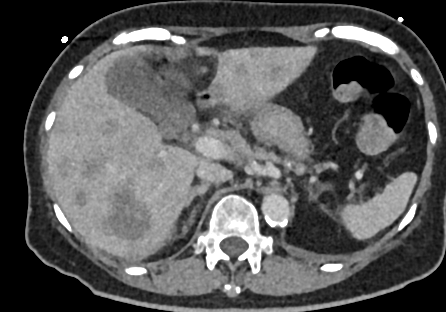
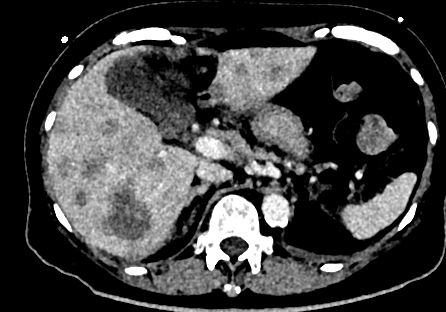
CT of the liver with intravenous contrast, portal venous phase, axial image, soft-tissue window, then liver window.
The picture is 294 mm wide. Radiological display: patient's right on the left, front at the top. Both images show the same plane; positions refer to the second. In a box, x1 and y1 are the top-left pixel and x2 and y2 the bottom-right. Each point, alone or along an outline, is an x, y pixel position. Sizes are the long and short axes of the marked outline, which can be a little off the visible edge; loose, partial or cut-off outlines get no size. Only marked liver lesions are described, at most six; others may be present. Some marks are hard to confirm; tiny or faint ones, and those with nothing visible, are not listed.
- Findings: This slice shows at least eight marked areas, which belong to at least seven liver lesions. (1) Lobulated poorly enhancing, hypoattenuating lesion in the right lobe, posteriorly, at (129, 219). (2a) Hypoattenuating part, in the right lobe, at (90, 162). (3) Hypoattenuating focal lesion in the liver, at (252, 106). It is larger on the slices above. (4) Rounded hypoattenuating focal lesion in the right liver lobe, at (111, 126). (2b) 10 x 9 mm hypoattenuating, poorly enhancing part in the right lobe, outline 80,190 84,192 86,197 85,202 82,205 78,205 74,201 75,193. (5) 9 mm hypoattenuating lesion in the left lobe, outline 274,65 281,69 280,73 275,77 271,76 269,73 270,68.
- Appearance: Lesion 1 measures about 50 HU against about 100 HU in the liver around it. It may consist of adjoining lesions.
- Impression: Multiple liver lesions in both lobes. All are hypoattenuating to the liver.